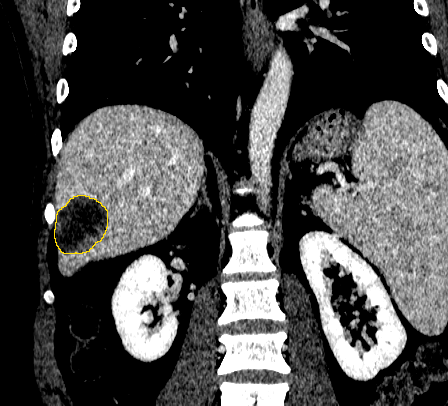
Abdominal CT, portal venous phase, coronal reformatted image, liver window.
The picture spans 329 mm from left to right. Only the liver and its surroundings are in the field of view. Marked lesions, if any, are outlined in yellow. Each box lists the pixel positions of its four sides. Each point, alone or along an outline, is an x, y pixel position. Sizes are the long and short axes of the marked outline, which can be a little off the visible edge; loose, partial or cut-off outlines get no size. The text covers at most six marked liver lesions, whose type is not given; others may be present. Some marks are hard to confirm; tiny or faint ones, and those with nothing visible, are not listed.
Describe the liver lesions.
This plane shows a hypoattenuating mass in the right liver lobe, about 4.5 x 3.7 cm.
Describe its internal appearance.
Its attenuation is about 35 HU; the adjacent liver is about 110 HU. It is partially enhancing.